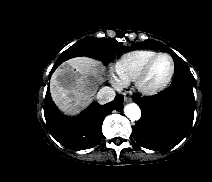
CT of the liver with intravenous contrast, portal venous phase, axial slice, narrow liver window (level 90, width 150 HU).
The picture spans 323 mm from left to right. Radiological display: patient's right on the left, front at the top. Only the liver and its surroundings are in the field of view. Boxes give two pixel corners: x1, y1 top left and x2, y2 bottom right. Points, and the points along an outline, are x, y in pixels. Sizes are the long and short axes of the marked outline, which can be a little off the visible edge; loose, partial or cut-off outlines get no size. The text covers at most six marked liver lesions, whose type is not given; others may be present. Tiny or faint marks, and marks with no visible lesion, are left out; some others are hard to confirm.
Findings: This slice shows a large hypoattenuating mass in the liver. It is hypoattenuating to the liver parenchyma by about 20 HU (85 versus 105 HU). It may consist of adjoining lesions. It lies at (71, 80).
Conclusion: Large hypoattenuating mass in the liver.